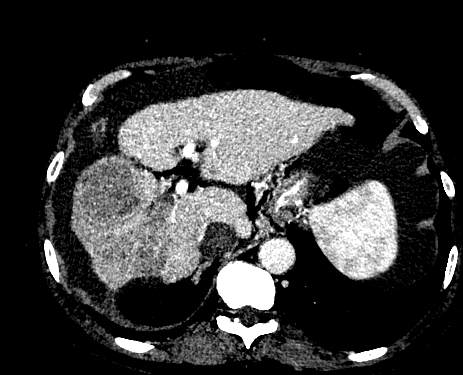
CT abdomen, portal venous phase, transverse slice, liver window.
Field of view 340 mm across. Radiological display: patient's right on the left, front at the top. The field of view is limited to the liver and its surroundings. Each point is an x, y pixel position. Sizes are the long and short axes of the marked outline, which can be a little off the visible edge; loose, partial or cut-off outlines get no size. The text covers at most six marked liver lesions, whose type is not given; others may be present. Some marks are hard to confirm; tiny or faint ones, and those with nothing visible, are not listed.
Two marked liver lesions are seen on this slice. (1) Round hypoattenuating lesion, 55 x 48 mm, in the right lobe, at (109, 190). (2) Lobulated slightly hypoattenuating lesion in the right liver lobe, at (150, 251). Lesion 1 is hypoattenuating to the liver parenchyma by about 25 HU (85 versus 110 HU).